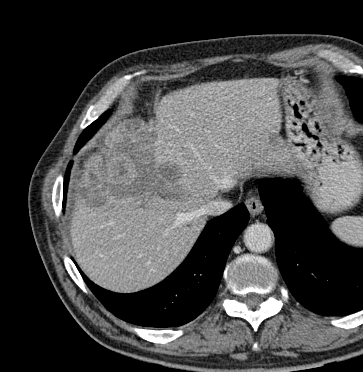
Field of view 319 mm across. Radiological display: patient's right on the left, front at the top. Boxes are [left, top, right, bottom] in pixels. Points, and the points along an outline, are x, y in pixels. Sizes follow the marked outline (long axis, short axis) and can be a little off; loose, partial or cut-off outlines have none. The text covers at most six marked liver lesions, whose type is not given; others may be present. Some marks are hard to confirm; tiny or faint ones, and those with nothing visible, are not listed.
CT of the liver with intravenous contrast, portal venous phase, axial image, abdominal window (level 50, width 400 HU).
A large lobulated poorly enhancing, hypoattenuating mass lesion is seen mainly in the right lobe. It is hypoattenuating to the liver parenchyma by about 35 HU (50 versus 85 HU). It may consist of adjoining lesions. Position: (130, 172).